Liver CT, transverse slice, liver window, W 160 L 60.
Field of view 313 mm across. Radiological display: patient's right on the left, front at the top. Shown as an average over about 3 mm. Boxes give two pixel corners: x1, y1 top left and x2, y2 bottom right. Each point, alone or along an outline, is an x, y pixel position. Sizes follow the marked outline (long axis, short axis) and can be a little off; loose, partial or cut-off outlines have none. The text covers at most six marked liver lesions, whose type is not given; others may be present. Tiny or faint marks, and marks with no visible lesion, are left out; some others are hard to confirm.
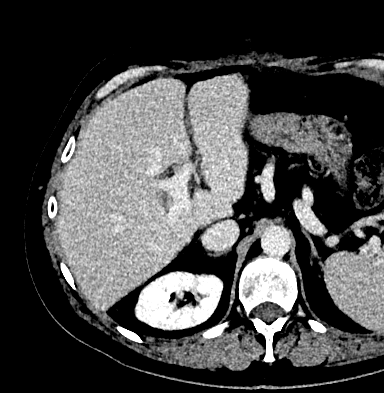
{"findings": "No marked lesion here. Liver attenuation is about 90 HU."}